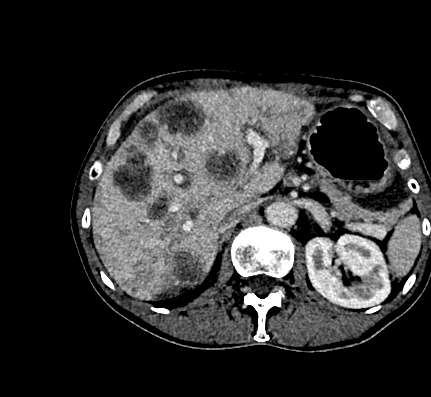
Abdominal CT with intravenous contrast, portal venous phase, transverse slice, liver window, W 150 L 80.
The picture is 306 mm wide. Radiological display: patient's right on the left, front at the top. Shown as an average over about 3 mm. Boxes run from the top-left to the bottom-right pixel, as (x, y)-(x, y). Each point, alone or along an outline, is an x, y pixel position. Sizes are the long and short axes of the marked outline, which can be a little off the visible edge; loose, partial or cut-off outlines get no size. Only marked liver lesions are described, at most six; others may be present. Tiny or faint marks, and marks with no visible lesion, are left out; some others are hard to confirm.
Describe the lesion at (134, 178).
Hypoattenuating, poorly enhancing mass lesion mainly in the right lobe, about 89 by 44 mm overall. It is hypoattenuating to the liver parenchyma by about 45 HU (45 versus 90 HU). It may consist of adjoining lesions.
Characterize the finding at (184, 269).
Hypoattenuating, poorly enhancing lesion in the right liver lobe, posteriorly. It measures about 55 HU against about 90 HU in the liver around it.
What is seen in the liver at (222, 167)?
Rounded hypoattenuating, poorly enhancing lesion in the liver, about 25 by 22 mm. It is hypoattenuating to the liver parenchyma by about 40 HU (50 versus 90 HU).